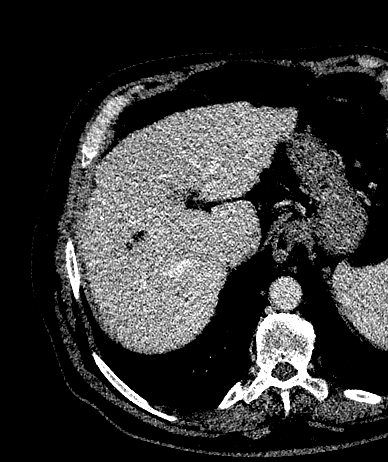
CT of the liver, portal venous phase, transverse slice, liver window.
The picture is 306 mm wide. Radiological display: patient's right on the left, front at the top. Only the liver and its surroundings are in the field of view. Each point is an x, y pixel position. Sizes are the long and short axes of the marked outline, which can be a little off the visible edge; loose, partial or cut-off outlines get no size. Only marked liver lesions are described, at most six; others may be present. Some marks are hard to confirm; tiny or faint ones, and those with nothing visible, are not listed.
Description: This slice shows two marked liver lesions. (1) Ovoid hypoattenuating focal lesion in the right lobe, at (140, 236). It is larger on the slices above. (2) Hypoattenuating lesion, in the right lobe, at (83, 205). Lesion 1's attenuation is about 5 HU; the adjacent liver is about 90 HU. It is well defined.
IMPRESSION: Multiple liver lesions in the right lobe.